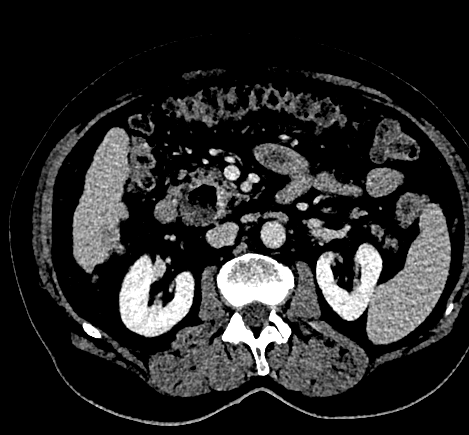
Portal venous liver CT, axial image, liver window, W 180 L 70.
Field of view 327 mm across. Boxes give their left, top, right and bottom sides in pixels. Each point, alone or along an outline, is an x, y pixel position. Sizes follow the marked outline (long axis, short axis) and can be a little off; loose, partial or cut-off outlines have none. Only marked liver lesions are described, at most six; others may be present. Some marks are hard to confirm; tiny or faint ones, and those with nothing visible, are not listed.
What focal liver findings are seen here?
A round hypoattenuating lesion is seen in the right liver lobe; it measures about 12 by 10 mm on this slice.
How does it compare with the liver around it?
It measures about 60 HU against about 85 HU in the liver around it.
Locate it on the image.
Position: left=101, top=227, right=115, bottom=242.